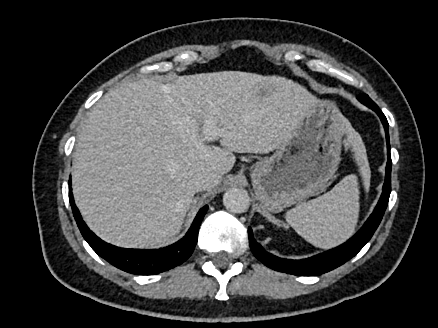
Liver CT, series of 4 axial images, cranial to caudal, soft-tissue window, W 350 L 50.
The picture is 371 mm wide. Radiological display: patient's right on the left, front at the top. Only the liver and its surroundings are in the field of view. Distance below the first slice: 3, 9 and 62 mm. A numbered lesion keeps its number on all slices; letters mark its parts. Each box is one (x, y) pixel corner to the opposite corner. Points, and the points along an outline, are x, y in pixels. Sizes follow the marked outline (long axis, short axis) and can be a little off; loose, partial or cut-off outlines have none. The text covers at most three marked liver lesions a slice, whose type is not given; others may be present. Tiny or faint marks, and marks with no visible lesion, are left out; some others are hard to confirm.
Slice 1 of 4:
(1) This slice shows a hypoattenuating lesion in the left liver lobe, about 17 x 11 mm. Its attenuation is about 60 HU; the adjacent liver is about 90 HU. It lies within (257, 83) to (275, 98).
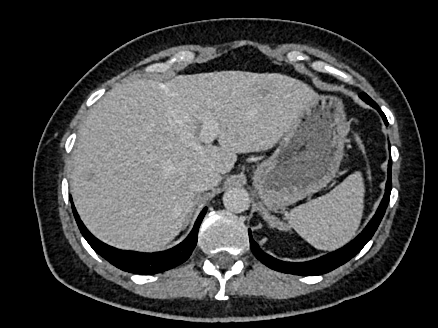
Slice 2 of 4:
Two focal liver lesions are marked on this slice. (1) 15 x 9 mm ovoid hypoattenuating focal lesion in the left liver lobe, within (258, 84) to (274, 97). (2) Hypoattenuating lesion, 10 x 9 mm, in the right hepatic lobe, within (83, 170) to (94, 180). Lesion 1's attenuation is about 60 HU; the adjacent liver is about 85 HU.
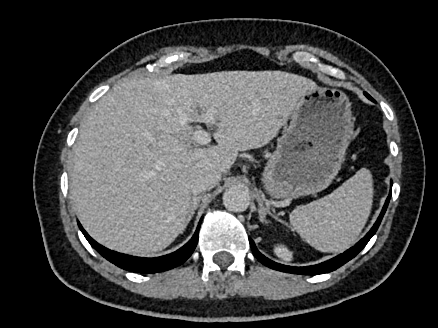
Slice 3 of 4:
(3) This slice shows a hypoattenuating lesion in the left liver lobe, about 4 mm. At this size it is too small to characterize. It lies within (277, 115) to (281, 118).
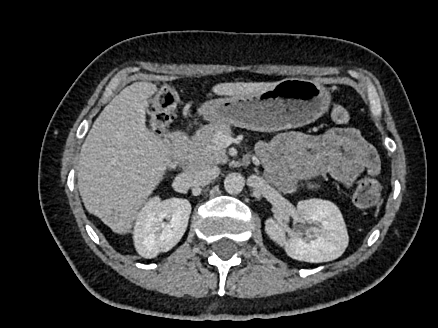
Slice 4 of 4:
(4) A slightly hypoattenuating lesion is seen in the right hepatic lobe, toward the back; it measures about 14 x 12 mm on this slice. It measures about 70 HU against about 85 HU in the liver around it. Its bounding box is (105, 209) to (121, 222).
Conclusion: Four marked liver lesions are seen on these slices in both lobes.